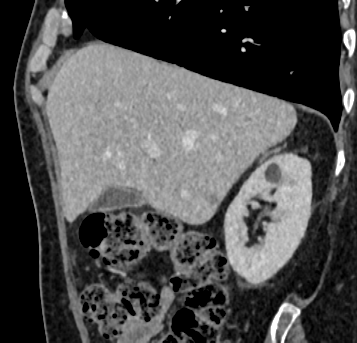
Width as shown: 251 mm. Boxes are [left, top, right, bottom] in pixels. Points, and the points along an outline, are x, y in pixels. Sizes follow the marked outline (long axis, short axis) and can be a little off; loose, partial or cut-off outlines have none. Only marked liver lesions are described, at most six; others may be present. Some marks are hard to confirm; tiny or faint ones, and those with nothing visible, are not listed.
Portal venous CT of the liver, sagittal reconstruction, soft-tissue window.
FINDINGS: There is a hypoattenuating lesion in the right lobe, measuring about 11 x 9 mm. It measures about 65 HU against about 105 HU in the liver around it. Its edge follows 207,191 216,193 218,200 214,204 210,204 205,200 204,193.
Impression: Hypoattenuating lesion in the right lobe, up to 1.1 cm here.